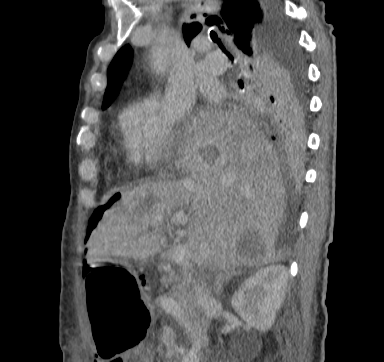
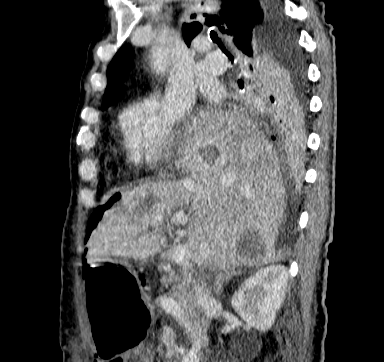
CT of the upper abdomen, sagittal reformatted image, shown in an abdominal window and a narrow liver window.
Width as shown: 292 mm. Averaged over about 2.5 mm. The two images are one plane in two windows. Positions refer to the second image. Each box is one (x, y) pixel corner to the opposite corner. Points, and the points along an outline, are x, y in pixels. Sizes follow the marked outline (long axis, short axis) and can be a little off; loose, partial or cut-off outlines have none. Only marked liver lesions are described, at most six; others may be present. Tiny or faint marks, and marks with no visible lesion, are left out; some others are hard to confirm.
Findings: This plane shows three marked liver lesions. (1) Round hypoattenuating lesion, 25 by 23 mm, in the right hepatic lobe, within (236, 228) to (265, 258). (2) Hypoattenuating lesion in the liver, at (145, 207). (3) 16 by 15 mm hypoattenuating lesion in the liver, within (199, 145) to (219, 164). Lesion 1 measures about 40 HU against about 70 HU in the liver around it.
IMPRESSION: Multiple liver lesions. All are hypoattenuating to the liver.